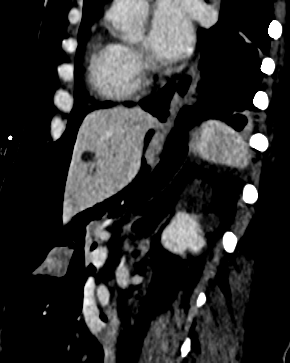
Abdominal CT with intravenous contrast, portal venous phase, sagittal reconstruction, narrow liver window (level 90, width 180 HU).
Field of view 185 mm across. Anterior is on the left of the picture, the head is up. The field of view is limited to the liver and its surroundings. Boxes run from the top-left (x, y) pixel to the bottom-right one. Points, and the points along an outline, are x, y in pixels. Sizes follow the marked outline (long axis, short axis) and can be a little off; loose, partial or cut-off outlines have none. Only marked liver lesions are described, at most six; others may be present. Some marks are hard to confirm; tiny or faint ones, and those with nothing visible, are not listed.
Description: Hypoattenuating lesion in the liver, about 9 mm. It is too small to characterize. Position: (82, 151) to (94, 162).
Impression: Hypoattenuating lesion in the liver, 9 mm on this plane.